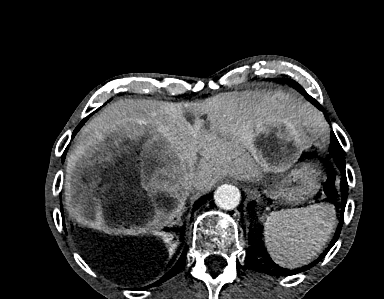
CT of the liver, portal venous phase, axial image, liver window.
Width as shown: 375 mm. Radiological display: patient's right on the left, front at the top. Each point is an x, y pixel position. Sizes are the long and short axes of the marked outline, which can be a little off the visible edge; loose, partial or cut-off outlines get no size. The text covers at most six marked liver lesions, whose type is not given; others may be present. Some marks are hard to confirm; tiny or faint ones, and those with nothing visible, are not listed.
On this image: At least three marked liver lesions are seen on this slice. (1) 11.6 x 10.6 cm round hypoattenuating mass lesion mostly in the right hepatic lobe, at (131, 180). (2) 4.6 x 3.7 cm hypoattenuating, poorly enhancing mass in the left hepatic lobe, at (274, 143). (3) Hypoattenuating focal lesion in the left hepatic lobe, at (194, 116). Lesion 1's attenuation is about 55 HU; the adjacent liver is about 95 HU. It enhances only in part, measuring from about 20 to 90 HU.
Summary: Multiple liver lesions in both lobes, up to 11.6 cm here. All are hypoattenuating to the liver.